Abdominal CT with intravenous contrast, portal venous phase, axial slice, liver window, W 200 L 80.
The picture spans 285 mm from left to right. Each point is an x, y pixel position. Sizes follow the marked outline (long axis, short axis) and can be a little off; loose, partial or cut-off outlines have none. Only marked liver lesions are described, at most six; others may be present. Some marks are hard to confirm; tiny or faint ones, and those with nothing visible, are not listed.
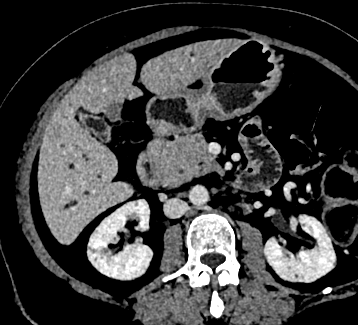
On this image: Two focal liver lesions are marked on this slice. (1) Round hypoattenuating, poorly enhancing lesion, 1.4 x 1.2 cm, in the liver, subcapsular, at (113, 110). (2) 0.4 cm hypoattenuating lesion in the left hepatic lobe, at (192, 54). Lesion 2 is too small to characterize. Lesion 1's attenuation is about 55 HU; the adjacent liver is about 90 HU.
Impression: Two liver lesions, the largest 1.4 cm on this slice.